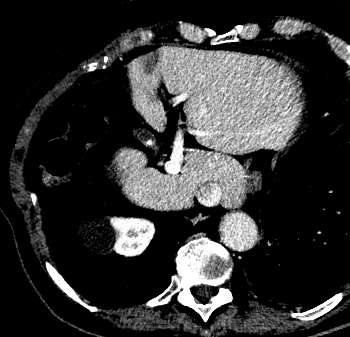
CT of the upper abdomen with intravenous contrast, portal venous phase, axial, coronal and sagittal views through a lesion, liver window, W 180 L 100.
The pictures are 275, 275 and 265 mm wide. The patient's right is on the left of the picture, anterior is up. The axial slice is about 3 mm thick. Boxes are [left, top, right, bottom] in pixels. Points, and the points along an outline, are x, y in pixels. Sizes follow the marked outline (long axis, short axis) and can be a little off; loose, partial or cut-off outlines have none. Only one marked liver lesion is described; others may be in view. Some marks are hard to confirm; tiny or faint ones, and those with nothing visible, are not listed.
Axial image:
A hypoattenuating lesion is seen in the liver, subcapsular; it measures about 20 by 15 mm on this slice. It is hypoattenuating to the liver parenchyma by about 55 HU (70 versus 125 HU). Outline: 153,51 158,51 159,60 155,70 151,73 147,73 143,70 140,60 143,56.
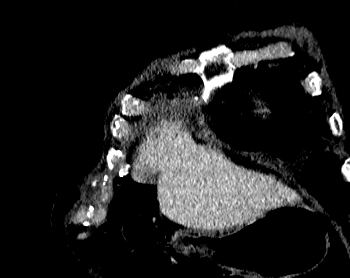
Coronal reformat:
Location on the image: (150, 175).
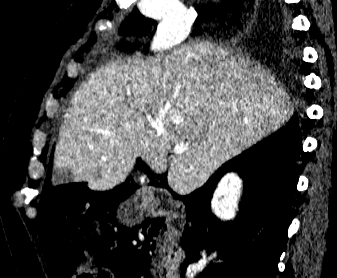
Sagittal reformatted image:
18 by 16 mm. Its edge follows 58,167 65,167 70,169 73,176 73,180 69,182 62,182 61,184 55,184 52,180 52,176 54,168.
Summary: Hypoattenuating lesion in the liver.